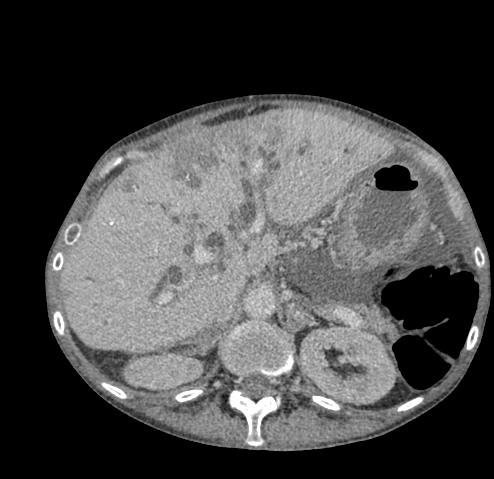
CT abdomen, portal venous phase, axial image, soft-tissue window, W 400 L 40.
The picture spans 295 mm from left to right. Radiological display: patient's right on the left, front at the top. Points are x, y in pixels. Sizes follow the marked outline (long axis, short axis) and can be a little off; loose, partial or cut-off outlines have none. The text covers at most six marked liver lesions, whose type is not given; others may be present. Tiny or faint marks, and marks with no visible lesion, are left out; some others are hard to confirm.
Description: This slice shows two marked liver lesions. (1) Large hypoattenuating lesion, mainly in the left lobe, abutting the liver capsule, at (190, 152). (2) 12 x 10 mm rounded hypoattenuating focal lesion in the liver, at (128, 184). Lesion 1's attenuation is about 70 HU; the adjacent liver is about 105 HU. It may consist of adjoining lesions.
Conclusion: Multiple liver lesions.